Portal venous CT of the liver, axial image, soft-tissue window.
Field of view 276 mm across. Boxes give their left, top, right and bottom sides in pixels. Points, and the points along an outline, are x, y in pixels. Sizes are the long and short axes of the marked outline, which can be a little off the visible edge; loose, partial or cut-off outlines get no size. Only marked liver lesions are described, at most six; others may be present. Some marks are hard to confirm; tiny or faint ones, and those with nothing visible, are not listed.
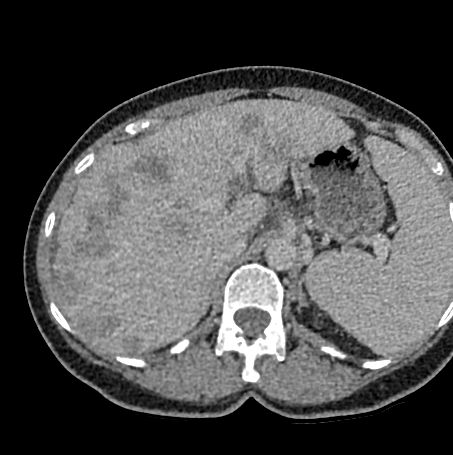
Findings: This slice shows seven marked areas, which belong to five liver lesions. (1a) Hypoattenuating part mostly in the right hepatic lobe, 89 by 28 mm overall, outline (148, 152) (159, 152) (168, 158) (171, 179) (143, 184) (129, 175) (126, 180) (129, 197) (124, 214) (111, 231) (108, 252) (69, 263) (65, 250) (83, 230) (78, 215) (80, 208) (100, 197) (103, 177) (111, 173) (127, 174) (132, 164). (1b) Hypoattenuating part, 22 by 18 mm, in the right liver lobe, within left=51, top=270, right=84, bottom=303. (2) Rounded poorly enhancing, hypoattenuating focal lesion in the left lobe, at (250, 125). This slice passes near its lower end. (1c) 17 by 12 mm ovoid poorly enhancing, hypoattenuating part in the right hepatic lobe, within left=164, top=217, right=190, bottom=236. (3) Hypoattenuating lesion, in the left hepatic lobe, at (280, 148). (4) Hypoattenuating, poorly enhancing lesion in the right lobe, at (108, 325). Part 1a is hypoattenuating to the liver parenchyma by about 30 HU (60 versus 90 HU). It is partially enhancing, ranging from about 25 to 90 HU. Its outline is notched, as when neighboring lesions touch.
Conclusion: Multiple liver lesions in both lobes, up to 8.9 cm here. All are hypoattenuating to the liver.